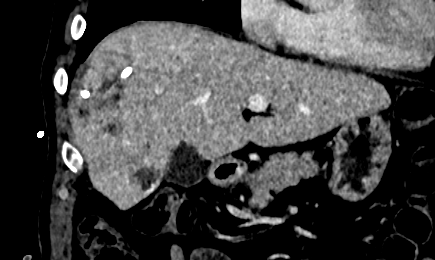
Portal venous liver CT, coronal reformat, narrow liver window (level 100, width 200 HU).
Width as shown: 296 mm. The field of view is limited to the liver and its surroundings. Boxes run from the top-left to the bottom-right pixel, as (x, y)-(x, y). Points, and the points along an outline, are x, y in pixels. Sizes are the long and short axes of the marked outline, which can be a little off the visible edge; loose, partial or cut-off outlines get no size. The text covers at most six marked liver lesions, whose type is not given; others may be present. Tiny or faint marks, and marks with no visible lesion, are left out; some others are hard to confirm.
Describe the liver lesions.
Three marked liver lesions are seen on this plane. (1) Hypoattenuating mass lesion, in the right hepatic lobe, at (110, 96). (2) Round poorly enhancing, hypoattenuating lesion, in the right hepatic lobe, at (145, 176). Only its margin lies in this plane. (3) Hypoattenuating lesion, 14 by 11 mm, in the right liver lobe, outline (112, 119) (116, 119) (122, 125) (120, 133) (111, 134) (103, 130) (104, 125).
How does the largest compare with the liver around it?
Lesion 1 measures about 70 HU against about 110 HU in the liver around it. It is partially enhancing, ranging from about 30 to 105 HU. It may consist of adjoining lesions.